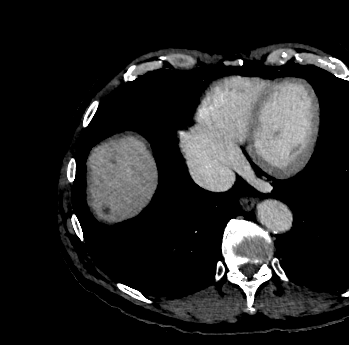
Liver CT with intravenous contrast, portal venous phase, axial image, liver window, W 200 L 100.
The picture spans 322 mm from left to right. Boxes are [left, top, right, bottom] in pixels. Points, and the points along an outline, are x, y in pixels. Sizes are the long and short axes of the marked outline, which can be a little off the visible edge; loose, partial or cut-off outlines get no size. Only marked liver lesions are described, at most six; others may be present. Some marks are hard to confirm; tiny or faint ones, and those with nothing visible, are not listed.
Findings: This slice shows a hypoattenuating lesion in the right hepatic lobe, about 7 mm. At this size it is too small to characterize. Location on the image: [103, 207, 109, 213].
Summary: Hypoattenuating lesion in the right hepatic lobe, up to 7 mm here.